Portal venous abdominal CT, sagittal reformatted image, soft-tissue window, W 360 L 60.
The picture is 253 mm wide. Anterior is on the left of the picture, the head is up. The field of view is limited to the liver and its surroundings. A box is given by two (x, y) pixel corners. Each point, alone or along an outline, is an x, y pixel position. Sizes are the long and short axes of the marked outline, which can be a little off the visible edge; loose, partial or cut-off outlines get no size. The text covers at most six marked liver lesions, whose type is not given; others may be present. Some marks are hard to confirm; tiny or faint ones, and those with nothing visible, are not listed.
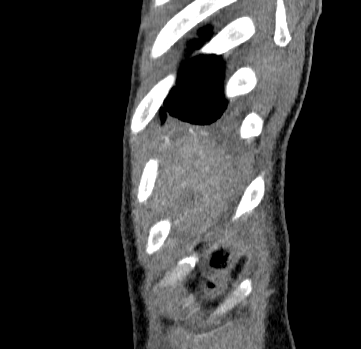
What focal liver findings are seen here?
A hypoattenuating lesion is seen in the right lobe.
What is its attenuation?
It is hypoattenuating to the liver parenchyma by about 20 HU (50 versus 70 HU). It could be a cluster of lesions or two adjacent lesions that have merged.
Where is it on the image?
Location on the image: (194, 197).